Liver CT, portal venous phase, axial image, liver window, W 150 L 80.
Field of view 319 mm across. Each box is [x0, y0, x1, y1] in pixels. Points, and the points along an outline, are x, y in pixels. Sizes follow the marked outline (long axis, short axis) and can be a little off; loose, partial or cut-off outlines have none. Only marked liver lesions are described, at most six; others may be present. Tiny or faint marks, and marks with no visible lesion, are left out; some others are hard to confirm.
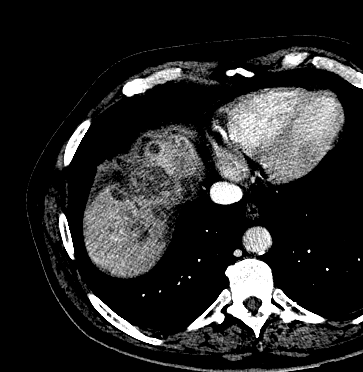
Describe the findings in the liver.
This slice shows four marked liver lesions. (1) Large poorly enhancing, hypoattenuating mass lesion, mostly in the right hepatic lobe, at (137, 179). (2) Round hypoattenuating lesion, 1.4 x 1.2 cm, in the right lobe, within [153, 205, 168, 218]. (3) Poorly enhancing, hypoattenuating focal lesion in the right lobe, at (142, 234). (4) Hypoattenuating lesion in the right liver lobe, subcapsular, at (167, 235).
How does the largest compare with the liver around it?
Lesion 1 is hypoattenuating to the liver parenchyma by about 35 HU (45 versus 80 HU). Its outline is notched, as when neighboring lesions touch.